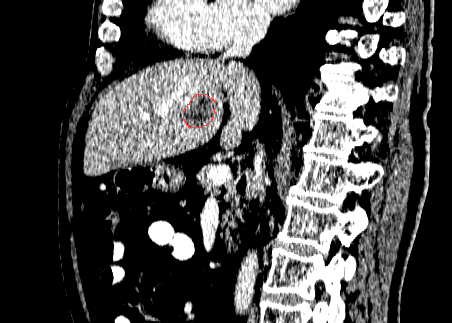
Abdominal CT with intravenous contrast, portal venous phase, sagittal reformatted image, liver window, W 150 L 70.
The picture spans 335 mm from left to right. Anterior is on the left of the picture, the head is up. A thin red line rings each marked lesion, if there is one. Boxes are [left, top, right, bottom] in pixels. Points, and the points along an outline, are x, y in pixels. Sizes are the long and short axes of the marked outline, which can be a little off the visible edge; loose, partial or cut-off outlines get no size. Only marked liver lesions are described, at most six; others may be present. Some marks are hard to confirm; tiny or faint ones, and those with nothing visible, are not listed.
On this image: This plane shows a hypoattenuating, poorly enhancing focal lesion in the left hepatic lobe, about 26 by 20 mm. It is hypoattenuating to the liver parenchyma by about 50 HU (50 versus 100 HU).
IMPRESSION: Hypoattenuating, poorly enhancing focal lesion, 2.6 cm, in the left hepatic lobe.